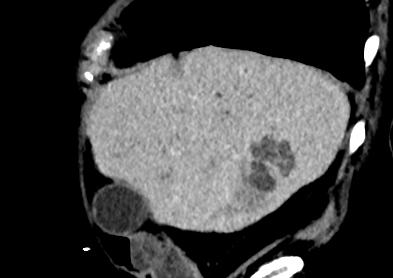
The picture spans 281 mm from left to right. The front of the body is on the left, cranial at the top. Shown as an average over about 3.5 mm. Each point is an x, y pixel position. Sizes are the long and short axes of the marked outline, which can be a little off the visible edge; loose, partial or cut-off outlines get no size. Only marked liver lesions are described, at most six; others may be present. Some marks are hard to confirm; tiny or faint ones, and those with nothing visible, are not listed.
Portal venous liver CT, sagittal reformatted image, liver window, W 200 L 70.
FINDINGS: This plane shows a hypoattenuating lesion in the right liver lobe. Its attenuation is about 60 HU; the adjacent liver is about 105 HU. It is partially enhancing, ranging from about 30 to 90 HU. It lies at (270, 159).
Impression: Hypoattenuating lesion in the right liver lobe.